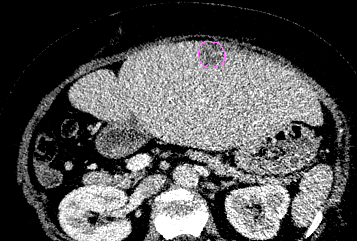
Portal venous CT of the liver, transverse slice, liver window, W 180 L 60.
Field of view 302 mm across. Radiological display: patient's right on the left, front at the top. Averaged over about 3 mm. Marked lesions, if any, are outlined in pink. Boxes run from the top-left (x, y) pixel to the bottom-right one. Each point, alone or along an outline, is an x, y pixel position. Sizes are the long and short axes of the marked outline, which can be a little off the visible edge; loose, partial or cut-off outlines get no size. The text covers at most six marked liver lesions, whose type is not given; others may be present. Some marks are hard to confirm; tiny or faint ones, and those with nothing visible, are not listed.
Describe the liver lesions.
There is a hypoattenuating, poorly enhancing lesion in the liver, measuring about 2.3 x 2.1 cm.
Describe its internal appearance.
Its attenuation is about 55 HU; the adjacent liver is about 90 HU.